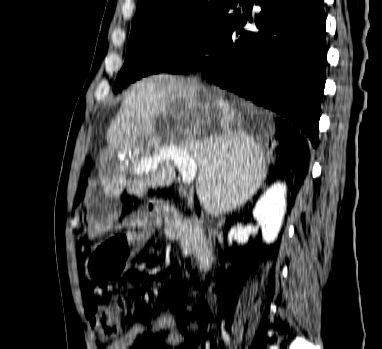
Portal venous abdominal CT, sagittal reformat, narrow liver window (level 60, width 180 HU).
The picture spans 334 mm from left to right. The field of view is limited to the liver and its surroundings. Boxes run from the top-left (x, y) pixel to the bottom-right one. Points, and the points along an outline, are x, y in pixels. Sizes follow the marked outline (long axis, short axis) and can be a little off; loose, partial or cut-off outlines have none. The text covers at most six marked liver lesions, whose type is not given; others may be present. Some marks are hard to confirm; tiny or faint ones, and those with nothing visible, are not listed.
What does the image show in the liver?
One marked liver lesion appears as four separate parts on this plane. (1a) Poorly enhancing, hypoattenuating part, 64 by 47 mm, in the liver, outline 205,89 213,89 214,99 223,111 223,133 219,133 218,136 206,136 205,139 193,139 190,136 184,142 159,139 154,128 154,120 157,114 164,110 168,100 172,97 187,97 188,100 194,100 198,91. (1b) Large hypoattenuating part mainly in the left lobe, at (104, 193). (1c) Hypoattenuating part, in the right lobe, posteriorly, at (256, 124). (1d) Hypoattenuating part, in the liver, at (145, 144).
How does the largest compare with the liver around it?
Part 1a is hypoattenuating to the liver parenchyma by about 35 HU (50 versus 85 HU).